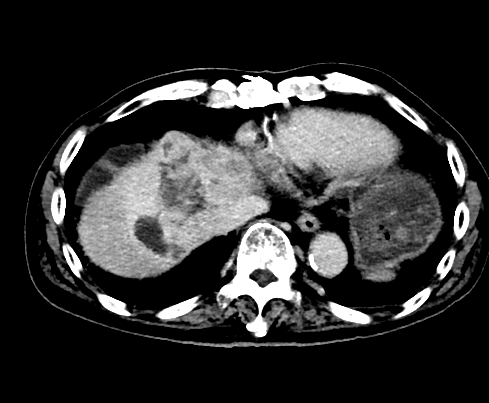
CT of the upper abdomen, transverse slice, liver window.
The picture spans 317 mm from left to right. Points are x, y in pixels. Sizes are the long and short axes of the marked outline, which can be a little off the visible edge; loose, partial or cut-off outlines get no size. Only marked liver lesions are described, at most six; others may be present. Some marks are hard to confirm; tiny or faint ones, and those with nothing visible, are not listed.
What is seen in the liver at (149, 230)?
Hypoattenuating focal lesion in the right liver lobe, about 2.9 x 1.8 cm. It is hypoattenuating to the liver parenchyma by about 70 HU (30 versus 100 HU).
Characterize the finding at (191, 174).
Slightly hypoattenuating lesion mainly in the right lobe. It is hypoattenuating to the liver parenchyma by about 15 HU (85 versus 100 HU). Its attenuation is heterogeneous, from about 50 to 105 HU.